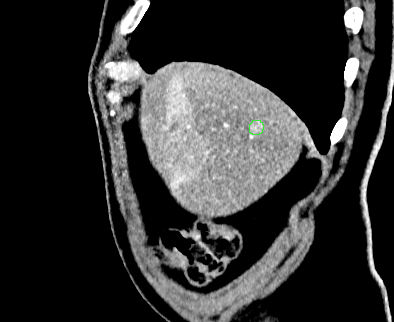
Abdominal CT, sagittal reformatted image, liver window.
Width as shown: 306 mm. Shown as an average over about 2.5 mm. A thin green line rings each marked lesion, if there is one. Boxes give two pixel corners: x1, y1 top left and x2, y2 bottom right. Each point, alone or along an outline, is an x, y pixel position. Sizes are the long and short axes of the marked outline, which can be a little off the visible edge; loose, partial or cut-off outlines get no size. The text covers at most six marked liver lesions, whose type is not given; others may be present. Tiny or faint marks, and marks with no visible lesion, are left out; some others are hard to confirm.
There is a rounded hyperattenuating lesion in the right liver lobe, posteriorly, measuring about 1.1 x 1.0 cm. It is hyperattenuating to the liver parenchyma by about 40 HU (95 versus 55 HU).